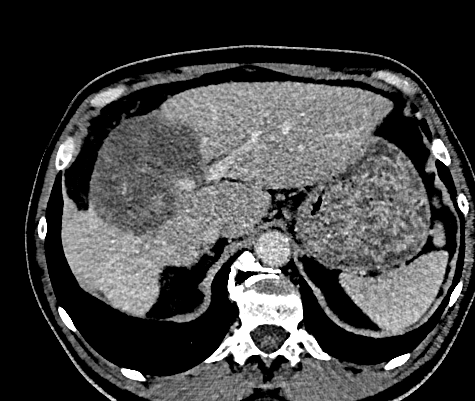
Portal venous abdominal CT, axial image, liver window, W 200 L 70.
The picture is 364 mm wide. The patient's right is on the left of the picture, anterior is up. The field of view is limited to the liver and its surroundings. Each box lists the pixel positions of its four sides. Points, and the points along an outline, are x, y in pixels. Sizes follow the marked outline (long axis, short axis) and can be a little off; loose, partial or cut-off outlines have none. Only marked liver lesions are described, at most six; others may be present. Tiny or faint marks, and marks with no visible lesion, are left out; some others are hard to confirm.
On this image: Hypoattenuating, poorly enhancing lesion mostly in the right hepatic lobe, abutting the liver capsule, about 9.9 x 7.7 cm. Its attenuation is about 45 HU; the adjacent liver is about 90 HU. Outline: (153, 114) (185, 125) (194, 131) (199, 139) (202, 170) (196, 177) (174, 180) (176, 200) (175, 214) (172, 218) (153, 232) (136, 235) (130, 231) (122, 231) (103, 221) (94, 210) (91, 190) (101, 154) (112, 132) (126, 121).
Impression: Hypoattenuating, poorly enhancing lesion, 9.9 cm, mostly in the right hepatic lobe.